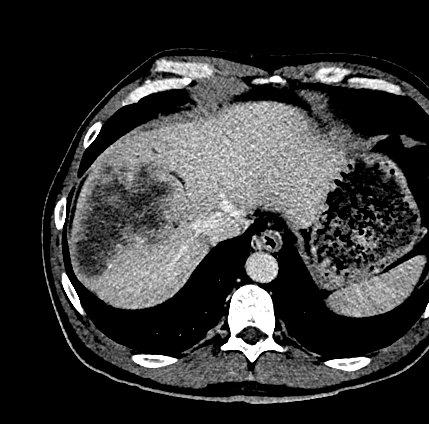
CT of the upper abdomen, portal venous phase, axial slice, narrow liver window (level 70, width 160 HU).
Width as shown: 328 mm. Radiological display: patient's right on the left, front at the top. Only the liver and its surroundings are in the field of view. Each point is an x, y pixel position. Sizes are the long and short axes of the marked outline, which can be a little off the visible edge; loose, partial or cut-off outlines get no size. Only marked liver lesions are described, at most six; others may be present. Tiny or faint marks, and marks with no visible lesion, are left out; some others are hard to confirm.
Findings: There is a lobulated hypoattenuating mass lesion mostly in the right hepatic lobe, measuring about 103 x 73 mm overall. It measures about 35 HU against about 85 HU in the liver around it. It is partially enhancing, ranging from about 10 to 75 HU. Its outline is notched, as when neighboring lesions touch.
IMPRESSION: Lobulated hypoattenuating mass lesion, 10.3 cm, mostly in the right hepatic lobe.